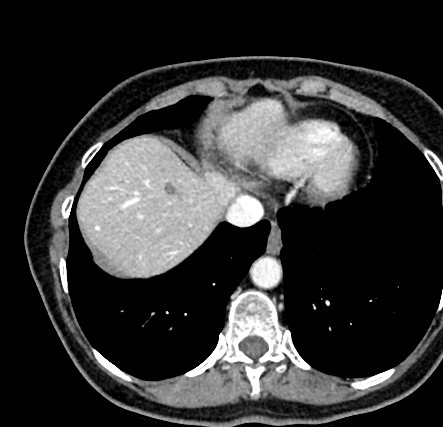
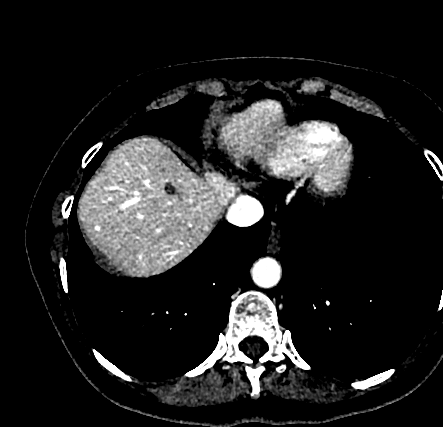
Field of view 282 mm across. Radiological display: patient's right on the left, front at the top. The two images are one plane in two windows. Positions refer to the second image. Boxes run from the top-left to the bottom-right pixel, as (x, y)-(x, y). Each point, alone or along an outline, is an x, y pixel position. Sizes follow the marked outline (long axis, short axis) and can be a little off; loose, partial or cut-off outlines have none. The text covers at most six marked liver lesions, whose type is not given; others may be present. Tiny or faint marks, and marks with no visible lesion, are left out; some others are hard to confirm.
Abdominal CT, axial slice, soft-tissue window, then liver window.
This slice shows a hypoattenuating lesion in the liver, about 0.8 x 0.6 cm. At this size it is too small to characterize. Location on the image: (165, 184)-(175, 194).